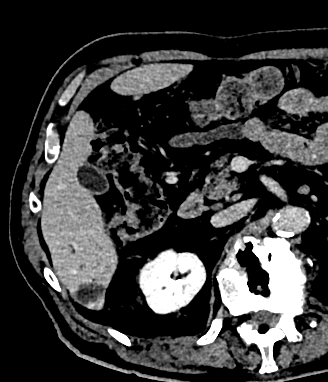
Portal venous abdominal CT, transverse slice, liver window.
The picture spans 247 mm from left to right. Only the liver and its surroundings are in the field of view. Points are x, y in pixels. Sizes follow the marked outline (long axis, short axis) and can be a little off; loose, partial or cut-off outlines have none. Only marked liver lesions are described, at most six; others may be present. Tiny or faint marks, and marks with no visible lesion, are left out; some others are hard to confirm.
- Findings: This slice shows a hypoattenuating lesion in the right liver lobe, posteriorly, abutting the liver capsule, about 22 by 15 mm.
- Appearance: It is hypoattenuating to the liver parenchyma by about 80 HU (25 versus 105 HU).
- Impression: Hypoattenuating lesion, 2.2 cm, in the right liver lobe.